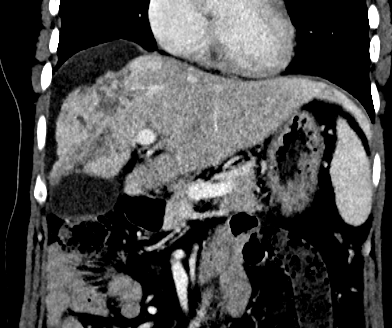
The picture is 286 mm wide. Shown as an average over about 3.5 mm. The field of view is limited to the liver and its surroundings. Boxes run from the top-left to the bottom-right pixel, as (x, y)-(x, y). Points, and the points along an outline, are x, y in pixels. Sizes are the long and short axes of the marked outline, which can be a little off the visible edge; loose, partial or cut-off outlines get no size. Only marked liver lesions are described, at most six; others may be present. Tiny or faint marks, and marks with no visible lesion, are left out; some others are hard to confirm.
CT of the upper abdomen with intravenous contrast, portal venous phase, coronal reformatted image, narrow liver window (level 80, width 160 HU).
{"findings": "There are three marked areas on this plane; they are parts of two liver lesions. (1a) Lobulated hypoattenuating part, 38 x 29 mm overall, in the right hepatic lobe, outline (121, 70) (127, 71) (122, 85) (124, 94) (130, 96) (130, 98) (122, 95) (120, 97) (120, 105) (113, 113) (102, 114) (95, 112) (95, 103) (92, 99) (83, 94) (83, 89) (93, 84) (105, 75) (117, 73). (1b) Hypoattenuating part, in the right liver lobe, at (102, 135). (2) 7 x 3 mm hypoattenuating lesion in the right hepatic lobe, outline (78, 115) (81, 115) (84, 123) (81, 123). At this size, lesion 2 is too small to characterize.", "appearance": "Part 1a's attenuation is about 75 HU; the adjacent liver is about 95 HU. It may consist of adjoining lesions.", "impression": "Multiple liver lesions in the right lobe. All are hypoattenuating to the liver."}